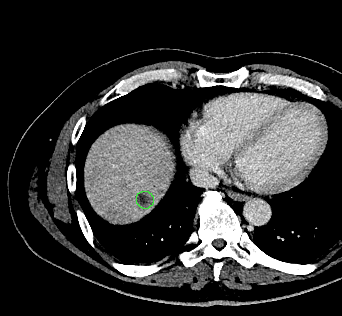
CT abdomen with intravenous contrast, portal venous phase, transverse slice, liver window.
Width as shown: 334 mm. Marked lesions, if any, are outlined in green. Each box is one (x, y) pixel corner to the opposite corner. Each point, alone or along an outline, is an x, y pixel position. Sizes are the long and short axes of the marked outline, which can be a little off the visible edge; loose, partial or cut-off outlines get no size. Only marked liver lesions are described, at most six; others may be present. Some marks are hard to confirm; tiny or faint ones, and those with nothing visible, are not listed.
There is a round hypoattenuating, poorly enhancing lesion in the right hepatic lobe, measuring about 16 x 15 mm. It measures about 40 HU against about 80 HU in the liver around it.